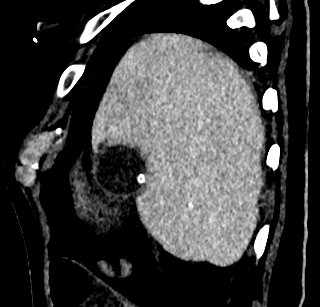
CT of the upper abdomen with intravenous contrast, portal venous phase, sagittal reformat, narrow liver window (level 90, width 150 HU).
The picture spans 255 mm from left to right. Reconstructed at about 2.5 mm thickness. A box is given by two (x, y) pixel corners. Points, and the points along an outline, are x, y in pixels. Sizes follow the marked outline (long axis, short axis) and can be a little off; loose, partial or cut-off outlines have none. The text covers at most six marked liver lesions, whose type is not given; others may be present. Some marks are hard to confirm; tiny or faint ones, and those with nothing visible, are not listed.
This plane shows a hypoattenuating, poorly enhancing lesion in the right lobe, anteriorly. It is hypoattenuating to the liver parenchyma by about 50 HU (60 versus 110 HU). Position: (102, 143).